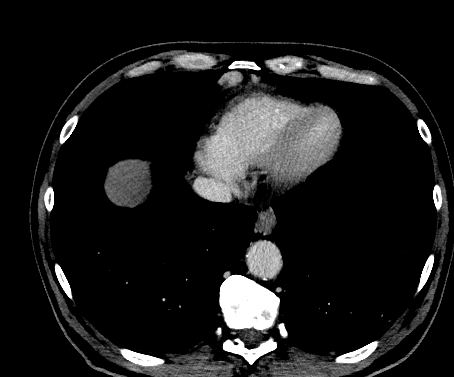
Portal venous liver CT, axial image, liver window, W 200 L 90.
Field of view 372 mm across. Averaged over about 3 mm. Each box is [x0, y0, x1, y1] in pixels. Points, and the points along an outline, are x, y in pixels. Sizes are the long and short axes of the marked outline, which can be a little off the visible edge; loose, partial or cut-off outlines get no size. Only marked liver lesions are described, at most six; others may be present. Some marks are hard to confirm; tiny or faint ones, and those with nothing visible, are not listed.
Description: There is a hypoattenuating mass in the right hepatic lobe. It is larger on the slices below. Its attenuation is about 60 HU; the adjacent liver is about 120 HU. Position: (125, 182).
IMPRESSION: Hypoattenuating mass in the right hepatic lobe.